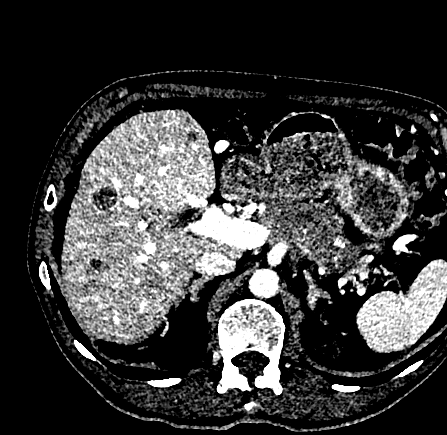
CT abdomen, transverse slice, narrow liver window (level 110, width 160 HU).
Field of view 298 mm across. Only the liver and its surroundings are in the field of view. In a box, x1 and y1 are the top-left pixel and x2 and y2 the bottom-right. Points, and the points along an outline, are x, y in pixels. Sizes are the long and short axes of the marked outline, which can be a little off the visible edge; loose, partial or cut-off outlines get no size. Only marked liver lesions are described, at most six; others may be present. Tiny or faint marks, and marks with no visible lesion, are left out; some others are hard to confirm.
On this image: This slice shows three marked liver lesions. (1) 1.6 x 1.4 cm hypoattenuating lesion in the right lobe, outline 102,188 109,188 115,194 114,203 104,209 96,205 93,199 94,194. (2) 0.5 cm hypoattenuating lesion in the right hepatic lobe, within x1=92 y1=260 x2=98 y2=266. (3) 0.5 cm hypoattenuating focal lesion in the liver, outline 190,133 194,133 195,138 191,138 189,136. At this size, lesions 2 and 3 are too small to characterize. Lesion 1 is hypoattenuating to the liver parenchyma by about 70 HU (60 versus 130 HU). It is well circumscribed.
IMPRESSION: Multiple liver lesions, up to 1.6 cm here. All are hypoattenuating to the liver.